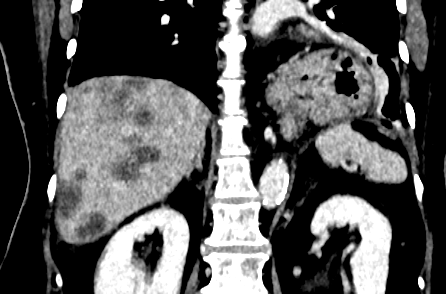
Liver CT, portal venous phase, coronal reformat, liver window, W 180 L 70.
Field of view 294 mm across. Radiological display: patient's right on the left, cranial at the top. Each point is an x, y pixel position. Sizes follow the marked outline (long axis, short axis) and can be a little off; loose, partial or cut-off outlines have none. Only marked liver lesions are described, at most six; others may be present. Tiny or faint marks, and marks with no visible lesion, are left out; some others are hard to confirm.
{"findings": "There are four marked areas on this plane; they are parts of two liver lesions. (1a) Lobulated hypoattenuating part, in the right liver lobe, subcapsular, at (119, 100). (1b) Hypoattenuating part, in the right liver lobe, at (130, 162). (2a) Hypoattenuating, poorly enhancing part, 36 by 17 mm, in the right hepatic lobe, at (69, 193). (2b) 24 by 16 mm ovoid hypoattenuating, poorly enhancing part in the right liver lobe, subcapsular, at (90, 227).", "appearance": "Part 1a is hypoattenuating to the liver parenchyma by about 25 HU (70 versus 95 HU). It could be a cluster of lesions or two adjacent lesions that have merged.", "impression": "Multiple liver lesions in the right lobe. All are hypoattenuating to the liver."}